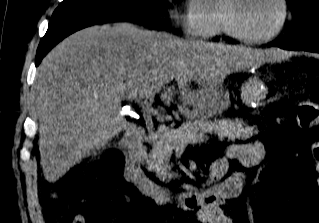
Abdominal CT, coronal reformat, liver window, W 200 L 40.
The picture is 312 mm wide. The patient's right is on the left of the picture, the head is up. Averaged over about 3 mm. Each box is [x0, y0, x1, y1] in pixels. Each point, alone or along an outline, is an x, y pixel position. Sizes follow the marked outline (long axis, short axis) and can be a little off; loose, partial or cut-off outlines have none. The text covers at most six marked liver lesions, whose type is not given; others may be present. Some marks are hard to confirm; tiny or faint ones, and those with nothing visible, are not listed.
FINDINGS: Focal lesion in the left hepatic lobe, subcapsular. It is heterogeneous, ranging from about -25 to 30 HU. Position: (205, 93).
Summary: Focal lesion in the left hepatic lobe.